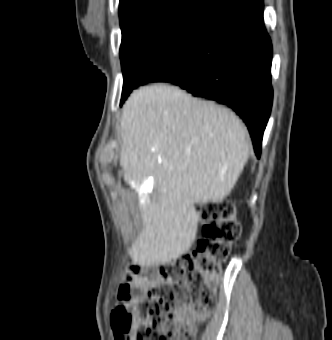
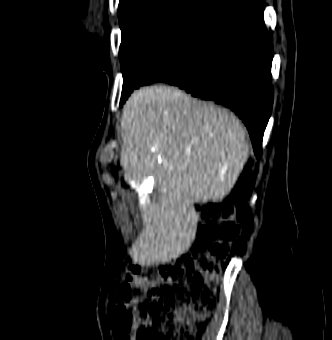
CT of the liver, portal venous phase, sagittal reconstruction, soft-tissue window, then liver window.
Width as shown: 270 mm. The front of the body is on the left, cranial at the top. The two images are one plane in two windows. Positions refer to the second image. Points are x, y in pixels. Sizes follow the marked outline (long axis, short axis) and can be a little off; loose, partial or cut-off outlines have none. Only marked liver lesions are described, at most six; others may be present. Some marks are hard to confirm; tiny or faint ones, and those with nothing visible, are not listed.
There is a markedly hyperattenuating lesion in the right hepatic lobe. It contains markedly hyperattenuating material (over 500 HU). Position: (148, 185).